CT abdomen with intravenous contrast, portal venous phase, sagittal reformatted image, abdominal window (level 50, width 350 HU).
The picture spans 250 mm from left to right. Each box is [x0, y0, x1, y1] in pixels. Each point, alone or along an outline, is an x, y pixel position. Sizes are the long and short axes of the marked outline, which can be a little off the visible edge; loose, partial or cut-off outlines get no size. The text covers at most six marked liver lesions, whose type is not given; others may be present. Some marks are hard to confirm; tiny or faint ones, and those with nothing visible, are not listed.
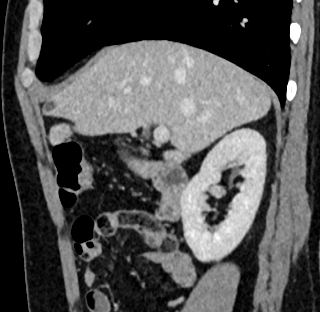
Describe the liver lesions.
Hypoattenuating lesion in the liver, about 9 mm. At this size it is too small to characterize.
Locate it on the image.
Its edge follows 48,101 54,102 55,107 53,109 45,109 46,102.